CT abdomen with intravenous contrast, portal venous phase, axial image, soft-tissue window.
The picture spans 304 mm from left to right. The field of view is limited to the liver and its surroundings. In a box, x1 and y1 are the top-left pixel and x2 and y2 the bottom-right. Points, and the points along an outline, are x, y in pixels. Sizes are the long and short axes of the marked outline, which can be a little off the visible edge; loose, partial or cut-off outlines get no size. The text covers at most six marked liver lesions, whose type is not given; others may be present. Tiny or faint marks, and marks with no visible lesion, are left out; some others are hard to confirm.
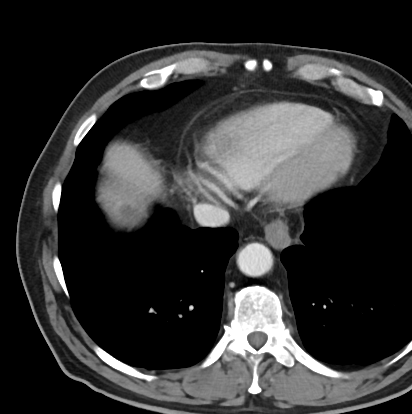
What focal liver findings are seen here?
There is a hypoattenuating focal lesion in the right lobe, subcapsular. This slice passes near its upper end.
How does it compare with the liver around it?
It is hypoattenuating to the liver parenchyma by about 70 HU (25 versus 95 HU).
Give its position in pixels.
Location on the image: (128, 215).